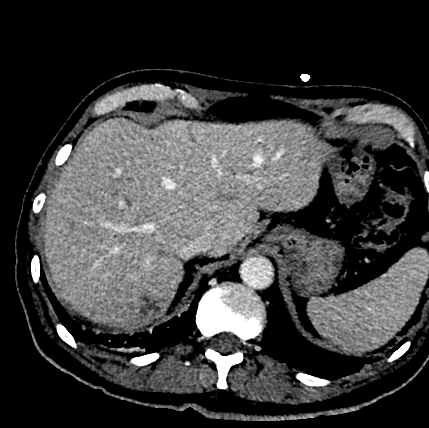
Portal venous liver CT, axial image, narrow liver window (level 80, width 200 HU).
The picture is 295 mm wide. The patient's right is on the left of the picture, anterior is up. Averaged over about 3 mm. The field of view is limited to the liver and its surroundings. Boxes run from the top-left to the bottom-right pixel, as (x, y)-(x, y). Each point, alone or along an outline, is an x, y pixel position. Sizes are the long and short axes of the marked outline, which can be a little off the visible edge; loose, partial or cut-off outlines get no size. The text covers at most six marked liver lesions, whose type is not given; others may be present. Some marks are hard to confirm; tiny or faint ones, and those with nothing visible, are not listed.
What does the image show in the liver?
A poorly enhancing, hypoattenuating lesion is seen in the right hepatic lobe, posteriorly; it measures about 17 x 15 mm on this slice.
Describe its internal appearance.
It measures about 45 HU against about 80 HU in the liver around it.
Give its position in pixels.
Outline: (145, 294) (153, 295) (162, 300) (163, 306) (160, 312) (156, 314) (145, 315) (140, 311) (140, 298).